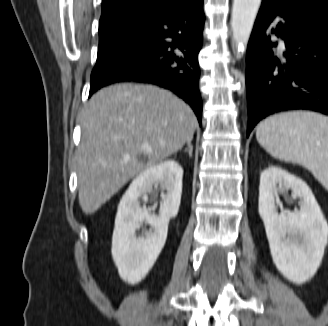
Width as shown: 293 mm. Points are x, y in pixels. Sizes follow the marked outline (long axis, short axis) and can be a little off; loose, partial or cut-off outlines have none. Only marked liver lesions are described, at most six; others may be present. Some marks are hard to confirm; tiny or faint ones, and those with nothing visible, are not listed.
Portal venous abdominal CT, coronal reformatted image, soft-tissue window, W 400 L 50.
A hypoattenuating lesion is seen in the right liver lobe; it measures about 1.2 x 1.0 cm on this plane. It is hypoattenuating to the liver parenchyma by about 70 HU (10 versus 80 HU). Its margin is well defined. Position: (142, 158).